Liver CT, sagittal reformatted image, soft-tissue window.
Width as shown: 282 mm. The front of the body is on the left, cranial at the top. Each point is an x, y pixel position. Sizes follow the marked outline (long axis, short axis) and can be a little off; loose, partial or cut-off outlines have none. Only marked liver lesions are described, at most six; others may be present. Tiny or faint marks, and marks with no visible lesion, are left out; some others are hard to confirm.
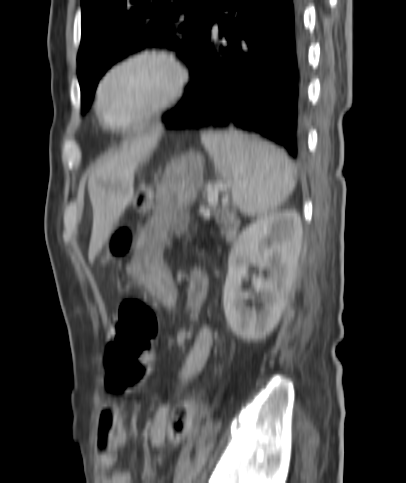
Findings: A hypoattenuating lesion is seen in the left hepatic lobe. It measures about 60 HU against about 85 HU in the liver around it. It lies at (114, 187).
Conclusion: Hypoattenuating lesion in the left hepatic lobe.